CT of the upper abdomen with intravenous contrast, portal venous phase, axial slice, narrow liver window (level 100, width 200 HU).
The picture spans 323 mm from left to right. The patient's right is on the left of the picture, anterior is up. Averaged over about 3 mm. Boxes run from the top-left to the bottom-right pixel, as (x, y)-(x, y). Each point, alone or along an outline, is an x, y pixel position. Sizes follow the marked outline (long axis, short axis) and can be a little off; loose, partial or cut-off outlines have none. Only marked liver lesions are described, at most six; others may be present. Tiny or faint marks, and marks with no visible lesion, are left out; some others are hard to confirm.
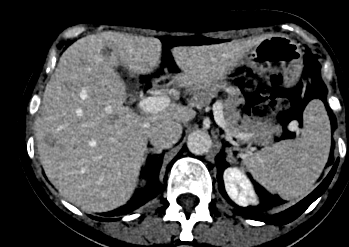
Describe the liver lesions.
At least two marked liver lesions are seen on this slice. (1) Hypoattenuating focal lesion, 12 x 11 mm, in the liver, outline (106, 44) (110, 45) (112, 48) (112, 51) (109, 56) (104, 56) (101, 53) (101, 49). (2) Hypoattenuating lesion, 12 x 10 mm, in the right liver lobe, outline (47, 135) (51, 135) (55, 139) (56, 141) (53, 146) (48, 145) (44, 141) (44, 138).
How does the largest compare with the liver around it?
Lesion 1 measures about 75 HU against about 115 HU in the liver around it.